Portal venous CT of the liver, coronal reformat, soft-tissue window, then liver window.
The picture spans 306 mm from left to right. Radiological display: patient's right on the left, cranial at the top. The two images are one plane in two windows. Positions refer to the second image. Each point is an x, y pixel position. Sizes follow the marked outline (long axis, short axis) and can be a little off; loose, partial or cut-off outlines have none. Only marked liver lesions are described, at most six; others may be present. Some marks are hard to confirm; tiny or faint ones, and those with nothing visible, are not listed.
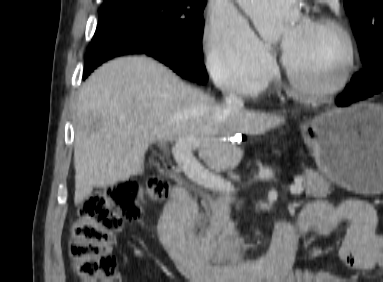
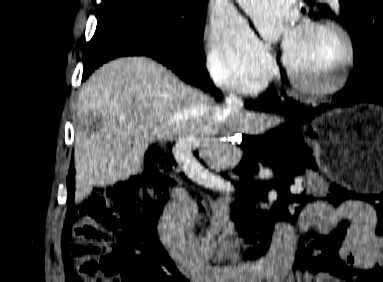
On this image: Hypoattenuating focal lesion in the right hepatic lobe, about 22 x 19 mm. Its attenuation is about 70 HU; the adjacent liver is about 100 HU.
Conclusion: Hypoattenuating focal lesion in the right hepatic lobe, up to 2.2 cm here.